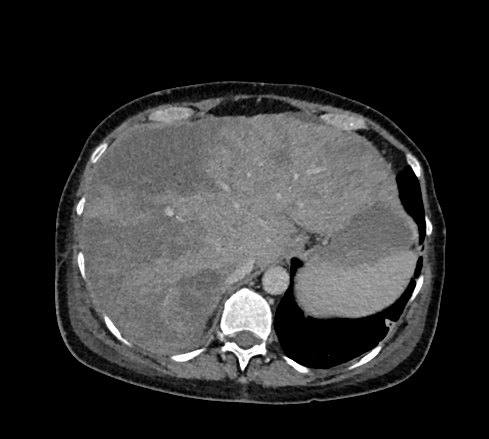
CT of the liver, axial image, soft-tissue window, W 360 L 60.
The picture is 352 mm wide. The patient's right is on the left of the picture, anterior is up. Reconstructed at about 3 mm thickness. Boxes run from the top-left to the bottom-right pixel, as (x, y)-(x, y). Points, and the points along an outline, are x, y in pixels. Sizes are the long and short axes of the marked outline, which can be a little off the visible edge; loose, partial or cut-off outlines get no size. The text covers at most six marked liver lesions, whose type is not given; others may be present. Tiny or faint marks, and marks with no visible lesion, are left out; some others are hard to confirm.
Findings: There are at least four marked areas on this slice; they are parts of at least three liver lesions. (1a) Large hypoattenuating part in the liver, at (149, 163). (2) Lobulated heterogeneous mass lesion, in the left hepatic lobe, at (351, 159). (1b) Hypoattenuating part, in the liver, at (194, 296). (3) Hypoattenuating lesion, in the left hepatic lobe, at (281, 148). Part 1a measures about 35 HU against about 60 HU in the liver around it. Its outline is notched, as when neighboring lesions touch.
Impression: Multiple liver lesions in both lobes.